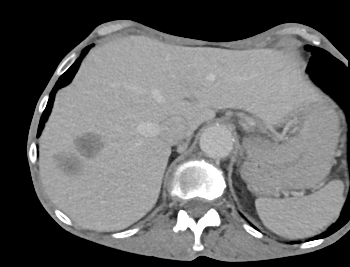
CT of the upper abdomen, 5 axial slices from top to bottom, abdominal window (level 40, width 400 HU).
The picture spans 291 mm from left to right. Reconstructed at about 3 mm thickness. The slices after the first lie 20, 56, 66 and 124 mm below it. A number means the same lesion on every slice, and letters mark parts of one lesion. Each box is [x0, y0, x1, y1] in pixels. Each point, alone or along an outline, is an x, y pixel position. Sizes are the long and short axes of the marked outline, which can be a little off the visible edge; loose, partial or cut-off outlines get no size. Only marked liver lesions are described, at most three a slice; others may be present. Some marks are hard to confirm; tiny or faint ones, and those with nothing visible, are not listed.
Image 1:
(1) Lobulated hypoattenuating lesion in the right liver lobe, about 44 by 23 mm overall. Its attenuation is about 50 HU; the adjacent liver is about 95 HU. It could be a cluster of lesions or two adjacent lesions that have merged. Outline: 85,133 94,133 99,135 103,142 103,146 95,156 90,158 86,157 81,158 82,169 80,173 74,176 67,175 60,170 56,165 54,160 54,155 63,153 73,153 76,150 74,140 76,137.
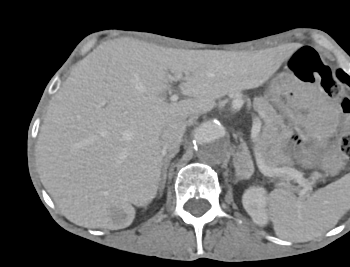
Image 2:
(2) Hypoattenuating lesion in the right lobe, posteriorly, about 17 by 14 mm. It is hypoattenuating to the liver parenchyma by about 35 HU (60 versus 95 HU). Position: [109, 207, 127, 224].
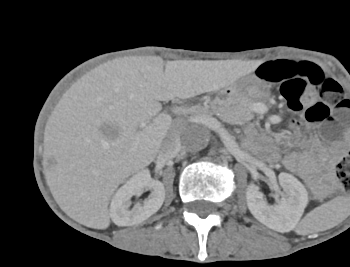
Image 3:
This slice shows two marked liver lesions. (3) Hypoattenuating focal lesion, 18 by 14 mm, in the right liver lobe, within [100, 123, 119, 140]. (4) Hypoattenuating lesion in the right lobe, at (51, 162). This slice passes near its upper end. Lesion 3 measures about 60 HU against about 95 HU in the liver around it.
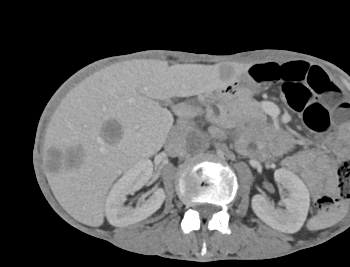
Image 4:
Three focal liver lesions are marked on this slice. (4) 37 by 22 mm hypoattenuating mass lesion in the right hepatic lobe, within [43, 145, 84, 173]. (3) Round hypoattenuating lesion, 22 by 19 mm, in the right hepatic lobe, within [100, 119, 122, 144]. (5) 15 by 14 mm rounded hypoattenuating lesion in the left lobe, within [219, 64, 234, 80]. Lesion 4's attenuation is about 55 HU; the adjacent liver is about 95 HU.
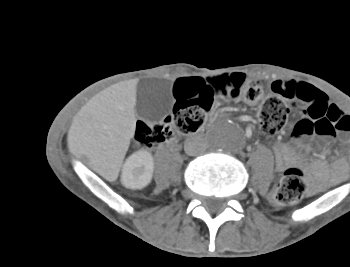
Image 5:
(6) This slice shows a hypoattenuating lesion in the right lobe, about 5 mm. It is too small to characterize. Location on the image: [81, 157, 87, 162].
Summary: These slices show six marked liver lesions in both lobes. The largest has a longest axial diameter of 46 mm over all slices, spans 32 mm from top to bottom and holds about 19 mL.